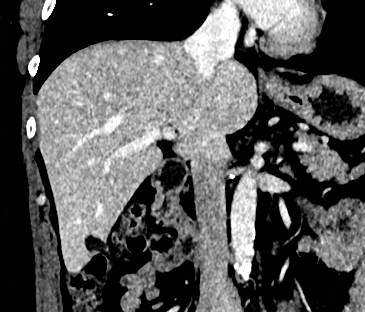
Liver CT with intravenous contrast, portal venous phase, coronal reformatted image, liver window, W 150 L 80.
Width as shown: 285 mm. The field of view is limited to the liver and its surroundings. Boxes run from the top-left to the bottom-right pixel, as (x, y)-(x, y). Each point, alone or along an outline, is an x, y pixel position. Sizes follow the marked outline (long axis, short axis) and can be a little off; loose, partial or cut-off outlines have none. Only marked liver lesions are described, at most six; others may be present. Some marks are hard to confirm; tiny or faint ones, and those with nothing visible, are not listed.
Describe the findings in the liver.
A hypoattenuating lesion is seen in the right hepatic lobe; it measures about 1.6 x 1.2 cm on this plane.
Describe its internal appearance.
It is hypoattenuating to the liver parenchyma by about 105 HU (5 versus 110 HU). Its margin is well defined.
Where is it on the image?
Position: (85, 236)-(103, 251).